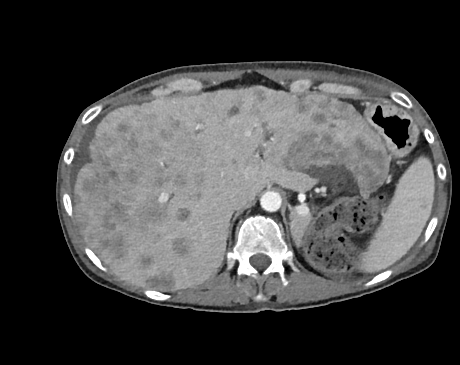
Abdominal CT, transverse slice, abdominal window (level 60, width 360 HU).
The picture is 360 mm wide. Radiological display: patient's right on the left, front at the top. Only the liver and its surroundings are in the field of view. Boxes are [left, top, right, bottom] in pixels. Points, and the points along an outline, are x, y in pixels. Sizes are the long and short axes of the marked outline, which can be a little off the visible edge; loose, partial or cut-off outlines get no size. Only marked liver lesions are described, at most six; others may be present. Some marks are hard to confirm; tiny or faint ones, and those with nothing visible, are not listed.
This slice shows at least ten marked areas, which belong to at least nine liver lesions. (1a) Large lobulated hypoattenuating part mainly in the right lobe, at (126, 155). (2) Large hypoattenuating lesion, mostly in the left hepatic lobe, at (315, 147). (3) Hypoattenuating focal lesion, 23 x 15 mm, in the right liver lobe, posteriorly, outline 161,272 171,274 174,280 174,285 170,289 166,290 150,288 146,284 146,279 151,275. (4) 16 x 15 mm round hypoattenuating lesion in the right liver lobe, toward the back, outline 177,238 185,238 190,241 191,250 187,255 181,256 174,251 173,241. (5) 13 x 10 mm ovoid hypoattenuating lesion in the left hepatic lobe, outline 256,89 262,89 265,91 267,97 265,102 259,102 256,99. (1b) 11 x 10 mm round hypoattenuating part in the right liver lobe, toward the back, outline 143,255 149,256 152,259 152,263 145,268 142,267 139,263 139,258. Part 1a is hypoattenuating to the liver parenchyma by about 20 HU (85 versus 105 HU). It may consist of adjoining lesions.